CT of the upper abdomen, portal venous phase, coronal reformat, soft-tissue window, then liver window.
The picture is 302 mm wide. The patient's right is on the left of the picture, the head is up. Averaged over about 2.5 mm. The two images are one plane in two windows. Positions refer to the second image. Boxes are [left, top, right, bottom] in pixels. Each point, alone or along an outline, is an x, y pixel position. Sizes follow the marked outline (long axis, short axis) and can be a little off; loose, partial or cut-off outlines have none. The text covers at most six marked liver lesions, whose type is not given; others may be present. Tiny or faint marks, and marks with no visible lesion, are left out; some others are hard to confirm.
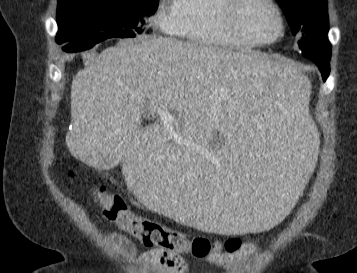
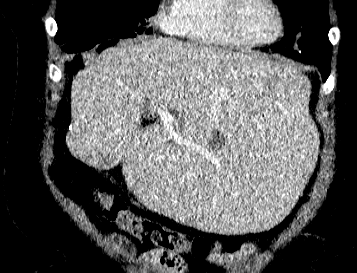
Hypoattenuating, poorly enhancing focal lesion in the liver, about 17 x 17 mm. It measures about 50 HU against about 95 HU in the liver around it. Location on the image: [207, 130, 226, 149].